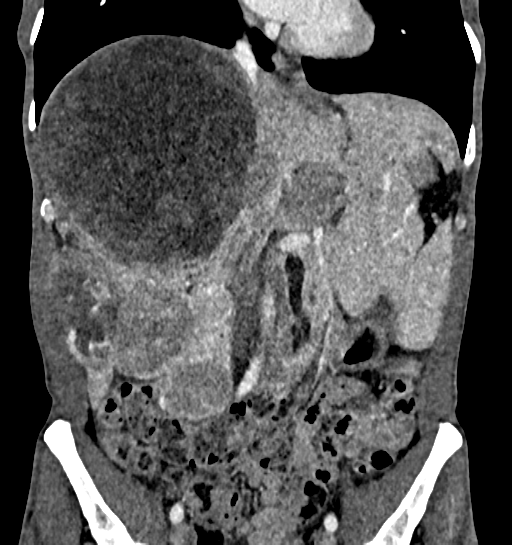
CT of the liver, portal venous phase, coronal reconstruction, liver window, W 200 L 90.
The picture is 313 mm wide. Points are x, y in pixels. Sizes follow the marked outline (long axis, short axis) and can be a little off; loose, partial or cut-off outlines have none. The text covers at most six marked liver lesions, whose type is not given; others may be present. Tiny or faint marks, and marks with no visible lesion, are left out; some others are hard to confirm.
- Findings: This plane shows at least four marked areas, which belong to at least three liver lesions. (1a) Large poorly enhancing, hypoattenuating part mostly in the right hepatic lobe, subcapsular, at (155, 141). (2) Large hypoattenuating mass in the right liver lobe, at (139, 328). (1b) Hypoattenuating part, 48 x 37 mm, in the liver, at (303, 201). (3) Lobulated faintly hypoattenuating lesion, in the liver, at (199, 385). This plane passes near its edge.
- Appearance: Part 1a measures about 35 HU against about 100 HU in the liver around it.
- Impression: Multiple liver lesions. All are hypoattenuating to the liver.